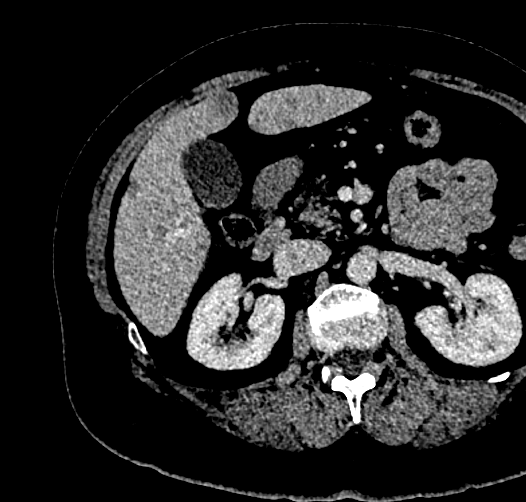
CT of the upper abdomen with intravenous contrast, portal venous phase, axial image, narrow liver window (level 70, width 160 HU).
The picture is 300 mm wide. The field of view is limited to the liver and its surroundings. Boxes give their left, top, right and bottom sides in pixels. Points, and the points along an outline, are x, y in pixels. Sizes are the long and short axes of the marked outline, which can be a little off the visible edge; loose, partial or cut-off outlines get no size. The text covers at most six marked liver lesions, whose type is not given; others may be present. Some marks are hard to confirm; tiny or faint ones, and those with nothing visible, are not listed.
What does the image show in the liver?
A faintly hypoattenuating lesion is seen in the liver.
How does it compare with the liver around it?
It measures about 55 HU against about 70 HU in the liver around it.
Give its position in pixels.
Position: (223, 104).